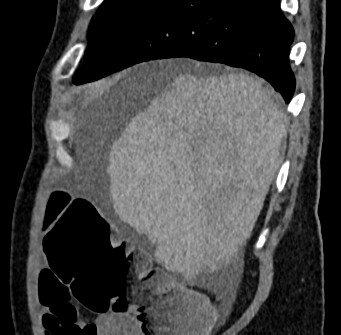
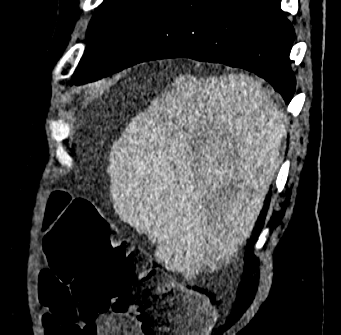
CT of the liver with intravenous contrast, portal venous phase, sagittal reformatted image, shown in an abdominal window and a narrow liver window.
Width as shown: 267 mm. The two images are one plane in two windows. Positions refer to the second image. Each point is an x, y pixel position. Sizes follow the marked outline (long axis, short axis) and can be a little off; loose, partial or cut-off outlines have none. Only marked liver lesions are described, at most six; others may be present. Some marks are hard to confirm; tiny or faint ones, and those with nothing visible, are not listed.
On this image: Two marked liver lesions are seen on this plane. (1) Lobulated lesion with heterogeneous contrast enhancement, in the right hepatic lobe, at (200, 152). (2) Slightly hypoattenuating lesion in the right lobe, at (214, 205). Lesion 1 could be a cluster of lesions or two adjacent lesions that have merged.
Conclusion: Two liver lesions in the right lobe on this plane.